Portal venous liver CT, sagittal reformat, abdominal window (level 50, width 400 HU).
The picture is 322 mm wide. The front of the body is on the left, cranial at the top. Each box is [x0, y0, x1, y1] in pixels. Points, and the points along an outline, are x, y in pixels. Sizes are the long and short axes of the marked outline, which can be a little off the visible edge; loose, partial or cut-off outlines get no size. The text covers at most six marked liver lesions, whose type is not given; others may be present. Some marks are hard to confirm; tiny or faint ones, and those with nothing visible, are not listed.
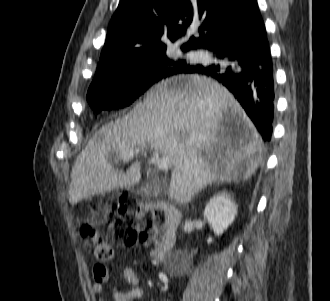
On this image: Five focal liver lesions are marked on this plane. (1) Large lobulated hypoattenuating mass, in the right lobe, at (220, 155). (2) Hypoattenuating lesion, 3.8 x 1.8 cm, mainly in the right lobe, within [157, 76, 195, 93]. (3) Hypoattenuating lesion, 1.7 x 1.4 cm, in the liver, within [105, 150, 121, 163]. (4) Round hypoattenuating lesion, 1.5 x 1.4 cm, in the right lobe, within [175, 129, 188, 142]. (5) 1.1 x 0.9 cm hypoattenuating focal lesion in the liver, within [95, 133, 104, 142]. Lesion 1 is hypoattenuating to the liver parenchyma by about 55 HU (30 versus 85 HU). It is partially enhancing, ranging from about -5 to 65 HU. It may consist of adjoining lesions.
IMPRESSION: Five liver lesions on this plane. All are hypoattenuating to the liver.